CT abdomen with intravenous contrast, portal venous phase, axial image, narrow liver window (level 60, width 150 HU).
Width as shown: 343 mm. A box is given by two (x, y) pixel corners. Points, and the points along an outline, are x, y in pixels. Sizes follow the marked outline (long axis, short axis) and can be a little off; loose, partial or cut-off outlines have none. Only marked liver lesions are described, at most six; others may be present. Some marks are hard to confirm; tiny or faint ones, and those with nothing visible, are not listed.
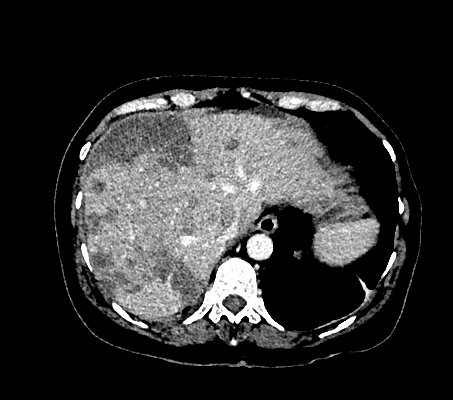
- Findings: There are seven marked areas on this slice; they are parts of two liver lesions. (1a) Lobulated hypoattenuating, poorly enhancing part in the liver, 8.2 x 4.3 cm overall, outline (153, 114) (174, 114) (182, 118) (190, 131) (192, 152) (196, 167) (181, 167) (175, 170) (168, 170) (161, 167) (156, 162) (155, 156) (149, 151) (140, 154) (134, 161) (130, 163) (107, 161) (96, 168) (90, 167) (90, 159) (96, 145) (111, 127) (129, 118). (1b) Large hypoattenuating part mainly in the right lobe, at (158, 264). (1c) Hypoattenuating part in the right hepatic lobe, at (94, 221). (1d) Poorly enhancing, hypoattenuating part, 1.8 x 1.4 cm, in the right lobe, toward the back, outline (95, 252) (104, 252) (109, 254) (112, 259) (111, 266) (106, 268) (94, 267) (90, 262) (90, 256). (2) Slightly hypoattenuating lesion in the liver, at (225, 216). (1e) 0.9 cm hypoattenuating part in the right hepatic lobe, outline (95, 181) (100, 181) (103, 183) (103, 188) (100, 191) (95, 191) (93, 189) (93, 184).
- Appearance: Part 1a measures about 45 HU against about 80 HU in the liver around it. It could be a cluster of lesions or two adjacent lesions that have merged.
- Impression: Multiple liver lesions in both lobes. All are hypoattenuating to the liver.